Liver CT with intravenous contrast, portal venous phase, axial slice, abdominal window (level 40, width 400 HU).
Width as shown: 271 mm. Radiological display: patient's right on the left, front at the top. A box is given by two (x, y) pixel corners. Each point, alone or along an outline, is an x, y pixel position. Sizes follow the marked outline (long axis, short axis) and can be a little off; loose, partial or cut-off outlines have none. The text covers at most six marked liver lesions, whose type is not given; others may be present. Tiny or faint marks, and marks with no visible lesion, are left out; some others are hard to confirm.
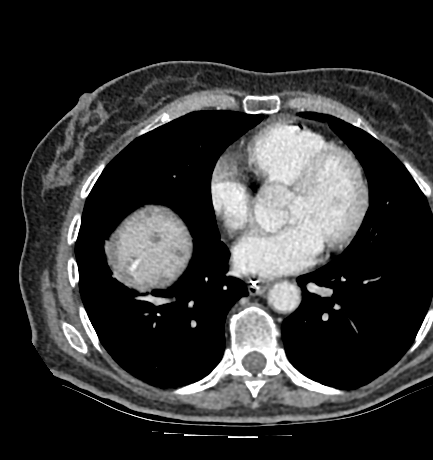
FINDINGS: Two focal liver lesions are marked on this slice. (1) Hypoattenuating lesion, 0.8 cm, in the right liver lobe, within (150, 232)-(161, 242). (2) 0.4 cm hypoattenuating lesion in the right lobe, within (176, 251)-(182, 255). At this size, both are too small to characterize.
IMPRESSION: Multiple liver lesions in the right lobe, up to 8 mm here.